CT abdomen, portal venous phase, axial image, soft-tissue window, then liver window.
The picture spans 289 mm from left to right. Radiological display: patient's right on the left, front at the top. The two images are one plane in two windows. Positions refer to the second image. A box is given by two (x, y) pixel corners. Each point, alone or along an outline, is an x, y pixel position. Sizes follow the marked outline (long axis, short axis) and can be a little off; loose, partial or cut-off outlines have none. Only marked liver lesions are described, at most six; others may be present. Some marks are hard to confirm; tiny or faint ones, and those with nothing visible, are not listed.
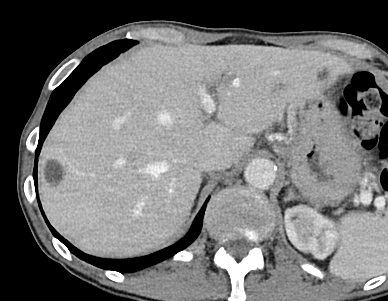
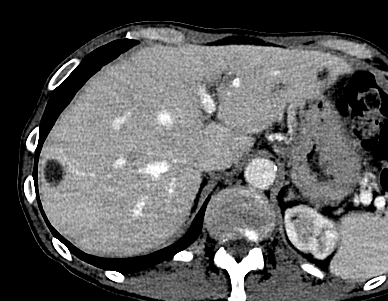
- Findings: Two focal liver lesions are marked on this slice. (1) Oval hypoattenuating lesion, 18 by 14 mm, in the right liver lobe, within (45, 160)-(62, 183). (2) Round hypoattenuating focal lesion, in the left lobe, at (324, 73). It is larger on the slices above.
- Appearance: Lesion 1's attenuation is about 20 HU; the adjacent liver is about 115 HU. It is well defined.
- Impression: Multiple liver lesions in both lobes, up to 1.8 cm here.